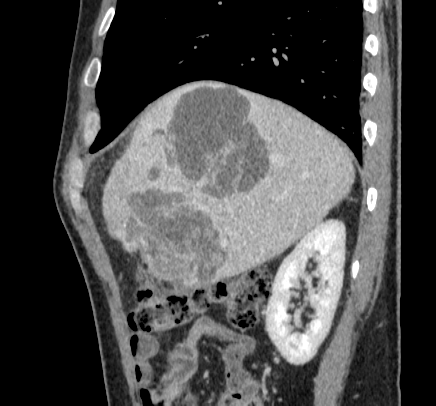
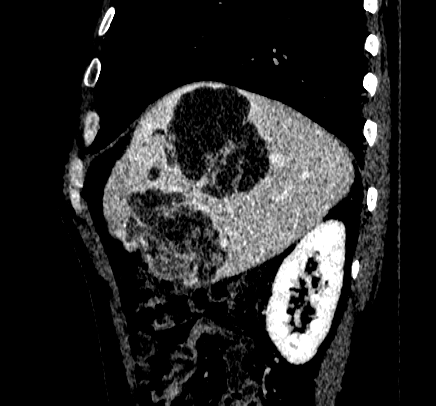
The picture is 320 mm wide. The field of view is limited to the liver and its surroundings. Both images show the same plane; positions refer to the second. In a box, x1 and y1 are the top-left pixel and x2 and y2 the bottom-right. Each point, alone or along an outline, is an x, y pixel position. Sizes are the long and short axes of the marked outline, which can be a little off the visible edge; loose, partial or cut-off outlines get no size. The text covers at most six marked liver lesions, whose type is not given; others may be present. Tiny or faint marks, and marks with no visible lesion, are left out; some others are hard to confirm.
CT of the upper abdomen with intravenous contrast, portal venous phase, sagittal reconstruction, shown in an abdominal window and a narrow liver window.
FINDINGS: This plane shows three marked areas, which belong to two liver lesions. (1a) Round hypoattenuating part, 8.5 x 7.2 cm, mainly in the right lobe, outline 204,86 215,89 216,87 232,87 242,94 248,103 247,119 263,140 268,154 267,172 249,190 234,191 223,196 208,194 201,190 198,183 187,179 168,160 166,148 175,110 184,94. (1b) Hypoattenuating part, 8.7 x 5.7 cm, mainly in the right lobe, outline 150,188 164,193 181,193 190,207 203,212 210,219 217,231 220,247 226,253 211,280 189,280 179,285 173,278 157,274 140,246 135,241 127,240 126,226 132,214 128,197 133,192 142,193. (2) 1.1 x 0.9 cm hypoattenuating lesion in the liver, outline 154,166 158,167 159,175 156,179 150,179 148,176 148,172 151,167. Part 1a's attenuation is about 30 HU; the adjacent liver is about 120 HU. It enhances only in part, measuring from about 10 to 80 HU. Its margin is well defined.
IMPRESSION: Multiple liver lesions, up to 8.7 cm here. All are hypoattenuating to the liver.